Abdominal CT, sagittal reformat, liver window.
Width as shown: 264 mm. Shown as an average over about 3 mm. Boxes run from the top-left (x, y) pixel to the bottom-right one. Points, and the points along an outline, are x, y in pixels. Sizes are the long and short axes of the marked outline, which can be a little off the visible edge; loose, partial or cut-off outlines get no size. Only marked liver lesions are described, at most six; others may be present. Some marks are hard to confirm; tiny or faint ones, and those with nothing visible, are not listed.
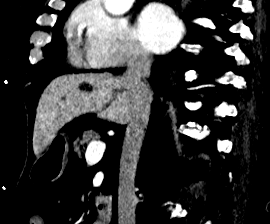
This plane shows two marked liver lesions. (1) 14 by 10 mm hypoattenuating lesion in the left hepatic lobe, outline 82,82 89,83 92,87 91,91 81,90 79,88 79,85. (2) Hypoattenuating focal lesion, 4 mm, in the left lobe, within (61, 96) to (65, 99). At this size, lesion 2 is too small to characterize. Lesion 1 measures about 20 HU against about 115 HU in the liver around it. Its margin is well defined.